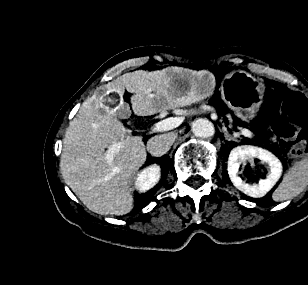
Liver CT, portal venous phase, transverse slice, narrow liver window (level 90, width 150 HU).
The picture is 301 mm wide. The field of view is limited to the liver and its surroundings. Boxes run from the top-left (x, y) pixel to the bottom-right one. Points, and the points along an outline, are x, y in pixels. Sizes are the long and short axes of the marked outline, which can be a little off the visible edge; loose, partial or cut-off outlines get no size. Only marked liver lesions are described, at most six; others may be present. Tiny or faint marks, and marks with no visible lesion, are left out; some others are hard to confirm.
This slice shows a hypoattenuating mass mainly in the left lobe, about 58 x 29 mm overall. It measures about 85 HU against about 110 HU in the liver around it. Its outline is notched, as when neighboring lesions touch. Its outline runs through 168,70 187,71 194,75 203,77 208,83 208,92 204,95 197,95 193,91 191,91 186,95 175,98 167,96 166,104 163,107 155,107 153,104 153,98 157,95 167,95 169,80 166,72.